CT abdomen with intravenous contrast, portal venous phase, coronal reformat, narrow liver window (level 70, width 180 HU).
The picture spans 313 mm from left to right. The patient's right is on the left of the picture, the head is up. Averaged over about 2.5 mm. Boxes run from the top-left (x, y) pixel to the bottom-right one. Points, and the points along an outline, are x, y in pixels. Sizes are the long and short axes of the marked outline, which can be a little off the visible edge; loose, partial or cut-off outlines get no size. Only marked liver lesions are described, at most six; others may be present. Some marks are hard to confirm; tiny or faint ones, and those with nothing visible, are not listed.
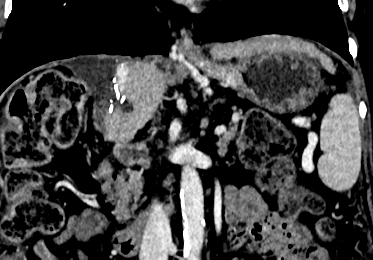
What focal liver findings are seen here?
There is a hypoattenuating focal lesion in the liver, measuring about 12 by 11 mm.
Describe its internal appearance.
It is hypoattenuating to the liver parenchyma by about 75 HU (15 versus 90 HU). It is well circumscribed.
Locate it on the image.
Its bounding box is (121, 99) to (133, 112).